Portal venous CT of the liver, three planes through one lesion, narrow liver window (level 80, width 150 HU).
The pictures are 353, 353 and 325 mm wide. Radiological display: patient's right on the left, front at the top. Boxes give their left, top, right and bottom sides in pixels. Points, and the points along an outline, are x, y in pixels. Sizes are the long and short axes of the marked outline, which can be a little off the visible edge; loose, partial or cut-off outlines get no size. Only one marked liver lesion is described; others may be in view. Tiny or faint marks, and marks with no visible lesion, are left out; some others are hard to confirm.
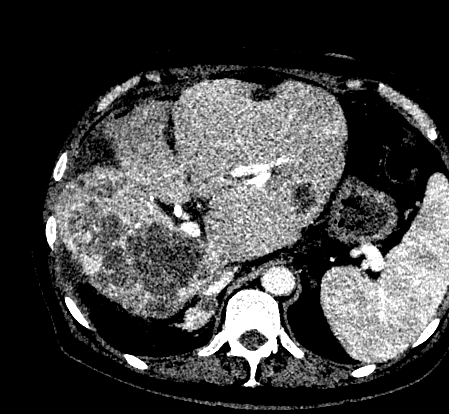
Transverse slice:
Oval hypoattenuating lesion in the left lobe, abutting the liver capsule, about 2.0 x 1.3 cm. Its attenuation is about 20 HU; the adjacent liver is about 100 HU. Its margin is well defined. It lies within left=251, top=85, right=275, bottom=101.
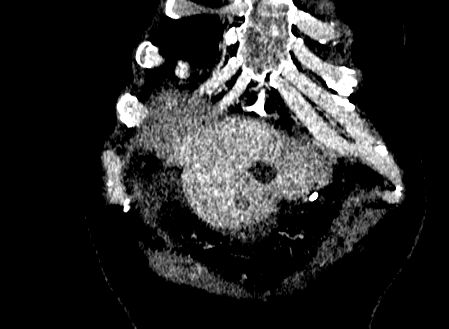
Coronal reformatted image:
2.1 x 1.6 cm. Location on the image: left=250, top=162, right=275, bottom=184.
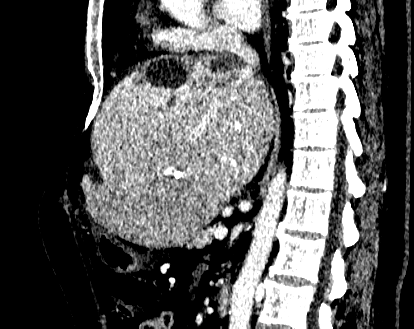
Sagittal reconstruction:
1.9 x 1.2 cm. Position: left=85, top=162, right=102, bottom=184.
Impression: The lesion spans 20 mm transverse, 14 mm anteroposterior and 18 mm craniocaudal, volume about 2.3 mL.